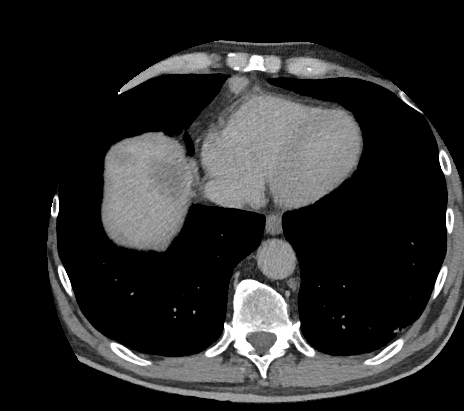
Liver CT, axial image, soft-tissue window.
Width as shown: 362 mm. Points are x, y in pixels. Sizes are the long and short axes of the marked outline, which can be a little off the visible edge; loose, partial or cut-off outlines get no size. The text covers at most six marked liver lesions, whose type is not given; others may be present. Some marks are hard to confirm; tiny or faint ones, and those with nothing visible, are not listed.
- Findings: A large heterogeneous mass is seen mostly in the right hepatic lobe. It is larger on the slices below.
- Appearance: Its outline is notched, as when neighboring lesions touch.
- Position: (168, 174).
- Impression: Large heterogeneous mass mostly in the right hepatic lobe on this slice.